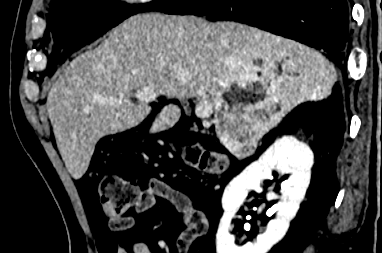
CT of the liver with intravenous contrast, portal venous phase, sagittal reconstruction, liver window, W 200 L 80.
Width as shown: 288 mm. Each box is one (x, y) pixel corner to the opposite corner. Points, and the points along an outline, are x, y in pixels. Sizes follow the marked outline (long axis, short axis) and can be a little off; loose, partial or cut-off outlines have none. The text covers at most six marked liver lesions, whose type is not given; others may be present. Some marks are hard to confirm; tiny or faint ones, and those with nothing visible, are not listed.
FINDINGS: One marked liver lesion appears as two separate parts on this plane. (1a) Hypoattenuating part in the right lobe, at (244, 99). (1b) 7 x 5 mm hypoattenuating part in the right liver lobe, toward the back, within (254, 60) to (262, 65). Part 1a measures about 75 HU against about 115 HU in the liver around it. It is partially enhancing, ranging from about 15 to 120 HU. It may consist of adjoining lesions.